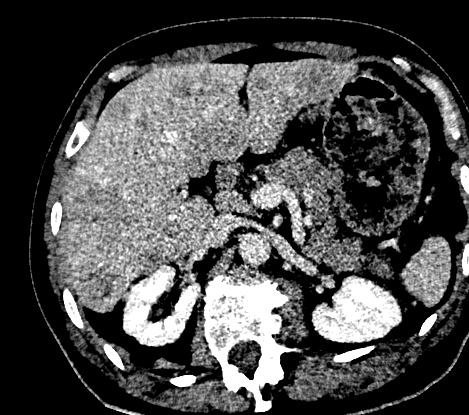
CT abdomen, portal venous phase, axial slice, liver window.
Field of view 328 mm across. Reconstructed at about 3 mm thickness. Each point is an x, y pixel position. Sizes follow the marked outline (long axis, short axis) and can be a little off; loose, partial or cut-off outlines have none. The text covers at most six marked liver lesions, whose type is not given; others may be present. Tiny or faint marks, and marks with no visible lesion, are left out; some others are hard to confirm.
This slice shows at least seven marked areas, which belong to at least six liver lesions. (1a) Lobulated mildly hypoattenuating part, in the right hepatic lobe, at (113, 216). (2) Rounded hypoattenuating mass lesion, 31 x 28 mm, in the right hepatic lobe, at (95, 283). (3) 35 x 18 mm mildly hypoattenuating mass in the left hepatic lobe, at (204, 83). (4) 17 x 15 mm round mildly hypoattenuating focal lesion in the liver, at (118, 110). (5) Round hypoattenuating lesion, 10 x 9 mm, in the left liver lobe, at (261, 84). (1b) Rounded hypoattenuating, poorly enhancing part, 10 x 8 mm, in the right lobe, at (153, 256). Part 1a is hypoattenuating to the liver parenchyma by about 10 HU (90 versus 100 HU). It may consist of adjoining lesions.